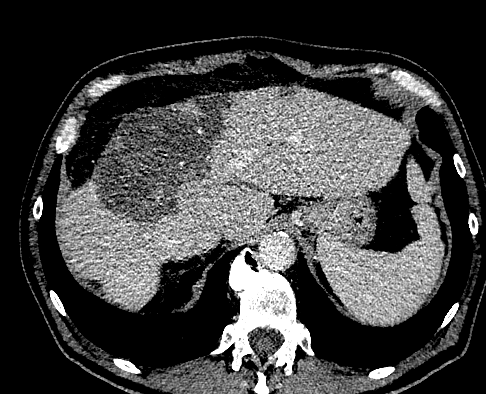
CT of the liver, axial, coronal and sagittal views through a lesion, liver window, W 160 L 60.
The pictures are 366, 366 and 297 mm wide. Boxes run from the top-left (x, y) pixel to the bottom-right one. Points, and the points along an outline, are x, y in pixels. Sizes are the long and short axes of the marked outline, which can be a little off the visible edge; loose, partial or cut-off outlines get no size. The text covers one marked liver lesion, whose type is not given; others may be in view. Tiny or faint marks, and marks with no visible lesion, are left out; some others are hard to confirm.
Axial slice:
There is an oval hypoattenuating focal lesion in the left hepatic lobe, abutting the liver capsule, measuring about 13 x 9 mm. It measures about 40 HU against about 75 HU in the liver around it. Location on the image: (278, 86) to (294, 98).
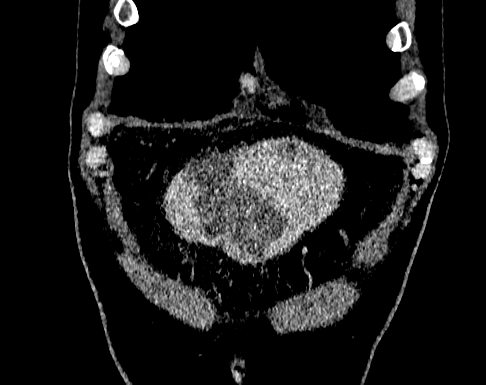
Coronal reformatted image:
It lies at (286, 151).
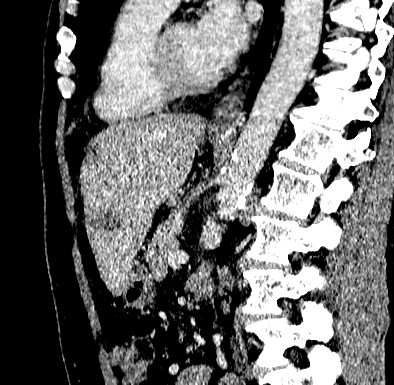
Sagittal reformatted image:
13 x 11 mm. Position: (86, 143) to (98, 158).
IMPRESSION: Oval hypoattenuating focal lesion in the left hepatic lobe.